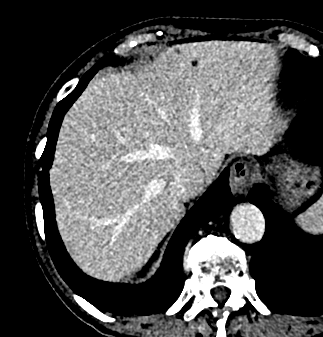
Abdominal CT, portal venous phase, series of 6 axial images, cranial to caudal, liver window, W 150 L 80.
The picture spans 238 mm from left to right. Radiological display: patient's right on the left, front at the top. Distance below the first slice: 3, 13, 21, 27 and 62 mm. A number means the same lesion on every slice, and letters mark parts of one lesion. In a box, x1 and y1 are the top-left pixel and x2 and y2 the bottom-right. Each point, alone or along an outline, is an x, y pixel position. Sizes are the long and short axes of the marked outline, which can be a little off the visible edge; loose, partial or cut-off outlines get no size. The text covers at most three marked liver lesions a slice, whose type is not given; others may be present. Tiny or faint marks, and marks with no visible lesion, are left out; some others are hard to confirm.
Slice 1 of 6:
(1) A hypoattenuating lesion is seen in the left lobe; it measures about 6 mm on this slice. At this size it is too small to characterize. It lies within x1=191 y1=59 x2=197 y2=66.
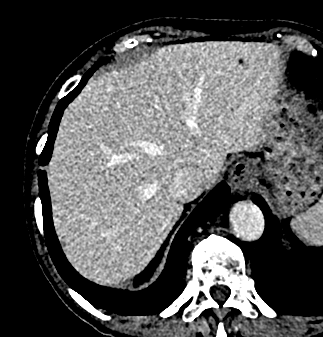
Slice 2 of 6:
(2) Hypoattenuating focal lesion in the left liver lobe, about 5 mm. It is too small to characterize. It lies within x1=238 y1=59 x2=243 y2=64.
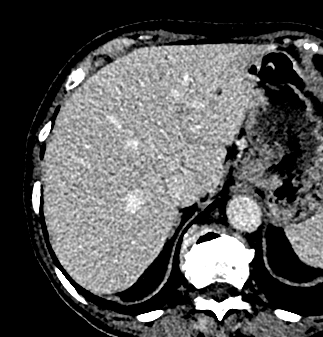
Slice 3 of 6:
(3) This slice shows a hypoattenuating focal lesion in the left hepatic lobe, about 4 mm. It is too small to characterize. Position: x1=217 y1=90 x2=220 y2=94.
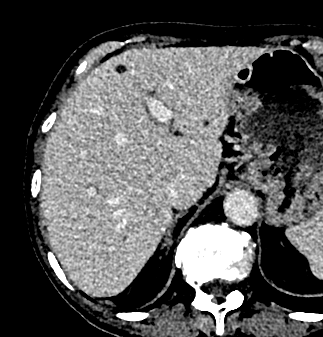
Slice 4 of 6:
Two marked liver lesions are seen on this slice. (4) 8 mm hypoattenuating lesion in the liver, within x1=115 y1=65 x2=125 y2=73. (5) 6 mm hypoattenuating focal lesion in the left hepatic lobe, within x1=203 y1=120 x2=209 y2=126. At this size, lesion 5 is too small to characterize.
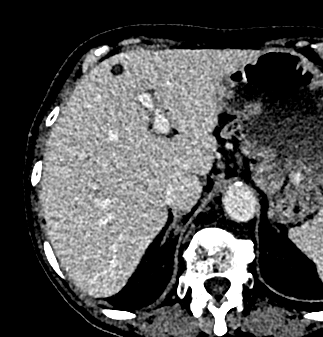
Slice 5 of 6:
(4) Hypoattenuating focal lesion in the liver, about 10 x 9 mm. Its attenuation is about 25 HU; the adjacent liver is about 105 HU. It is well defined. It lies within x1=111 y1=63 x2=123 y2=75.
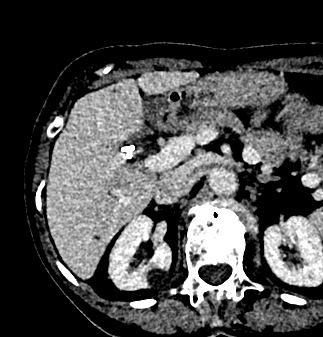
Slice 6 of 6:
(6) Hypoattenuating lesion in the right hepatic lobe, toward the back, about 6 x 4 mm. At this size it is too small to characterize. Location on the image: x1=93 y1=235 x2=100 y2=239.
Conclusion: Six liver lesions are marked in the scan in both lobes. The largest is 1.1 x 1.0 x 1.6 cm in extent (transverse x anteroposterior x craniocaudal), about 0.74 mL.